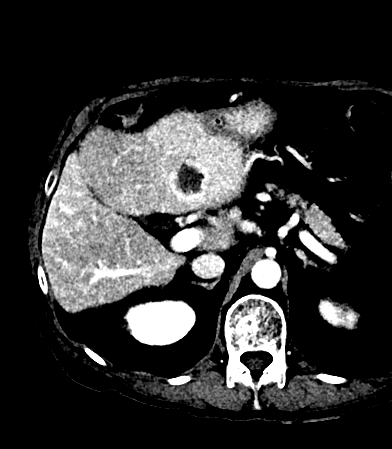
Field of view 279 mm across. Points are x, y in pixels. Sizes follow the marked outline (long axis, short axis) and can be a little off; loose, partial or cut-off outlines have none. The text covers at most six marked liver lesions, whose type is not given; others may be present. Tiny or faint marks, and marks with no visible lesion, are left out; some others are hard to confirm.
CT of the upper abdomen, axial image, narrow liver window (level 100, width 150 HU).
{"findings": "This slice shows a hypoattenuating focal lesion in the liver.", "appearance": "It is hypoattenuating to the liver parenchyma by about 95 HU (50 versus 145 HU). It is well circumscribed.", "position": "It lies at (189, 179).", "impression": "Hypoattenuating focal lesion in the liver."}